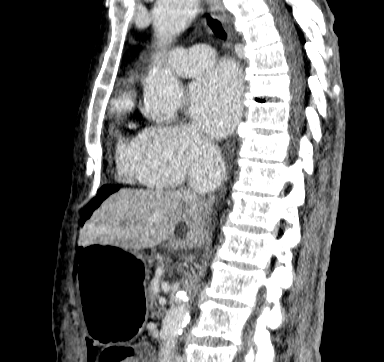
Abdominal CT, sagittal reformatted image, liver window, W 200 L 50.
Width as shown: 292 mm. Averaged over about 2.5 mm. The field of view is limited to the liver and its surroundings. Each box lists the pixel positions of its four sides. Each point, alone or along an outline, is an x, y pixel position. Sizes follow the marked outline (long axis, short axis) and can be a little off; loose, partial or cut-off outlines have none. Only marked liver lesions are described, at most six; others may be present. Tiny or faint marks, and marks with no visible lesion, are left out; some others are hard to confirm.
- Findings: There is an oval hypoattenuating focal lesion in the liver, measuring about 15 by 11 mm.
- Appearance: It measures about 10 HU against about 65 HU in the liver around it. It is well circumscribed.
- Position: left=174, top=221, right=188, bottom=239.
- Impression: Oval hypoattenuating focal lesion in the liver, up to 1.5 cm here.